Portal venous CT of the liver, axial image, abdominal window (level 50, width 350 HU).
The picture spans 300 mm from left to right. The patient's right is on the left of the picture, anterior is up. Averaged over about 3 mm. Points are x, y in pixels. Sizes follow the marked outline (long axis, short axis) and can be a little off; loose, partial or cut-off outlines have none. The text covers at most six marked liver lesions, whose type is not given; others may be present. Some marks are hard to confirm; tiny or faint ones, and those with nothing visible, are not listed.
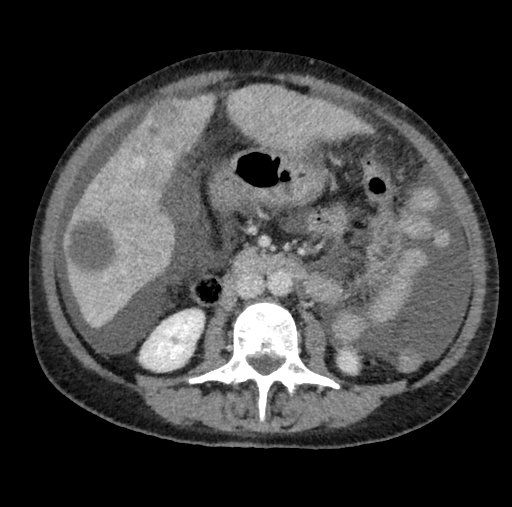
Two marked liver lesions are seen on this slice. (1) 32 by 30 mm hypoattenuating mass in the right liver lobe, at (91, 246). (2) Hypoattenuating lesion, in the liver, at (166, 114). Lesion 1 measures about 25 HU against about 100 HU in the liver around it.